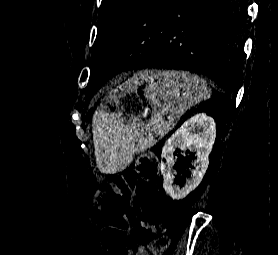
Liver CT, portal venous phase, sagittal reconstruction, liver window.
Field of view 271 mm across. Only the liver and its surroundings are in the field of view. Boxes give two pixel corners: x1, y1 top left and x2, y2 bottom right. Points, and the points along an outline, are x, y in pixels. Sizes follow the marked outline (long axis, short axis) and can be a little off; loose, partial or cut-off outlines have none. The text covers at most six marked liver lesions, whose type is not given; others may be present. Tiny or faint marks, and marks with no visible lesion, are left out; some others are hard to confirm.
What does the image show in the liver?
A hypoattenuating, poorly enhancing lesion is seen in the right lobe.
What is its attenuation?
It measures about 50 HU against about 100 HU in the liver around it.
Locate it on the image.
It lies at (129, 104).